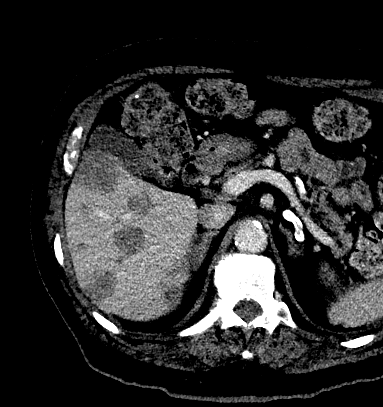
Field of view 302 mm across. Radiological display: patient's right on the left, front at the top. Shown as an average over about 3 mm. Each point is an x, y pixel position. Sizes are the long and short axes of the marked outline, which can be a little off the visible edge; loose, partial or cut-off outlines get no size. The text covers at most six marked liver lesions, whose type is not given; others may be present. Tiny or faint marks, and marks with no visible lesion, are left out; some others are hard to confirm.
CT of the upper abdomen with intravenous contrast, portal venous phase, transverse slice, liver window.
This slice shows at least seven marked areas, which belong to at least four liver lesions. (1) 38 by 35 mm rounded hypoattenuating, poorly enhancing mass lesion in the right lobe, at (98, 171). (2) Hypoattenuating lesion, 28 by 24 mm, in the right lobe, toward the back, at (98, 285). (3a) Hypoattenuating, poorly enhancing part, in the right liver lobe, at (129, 240). It is larger on the slices above. (3b) Hypoattenuating part, in the right liver lobe, at (141, 205). It is larger on the slices above. (3c) Oval poorly enhancing, hypoattenuating part, in the right liver lobe, toward the back, subcapsular, at (172, 293). This slice passes near its lower end. (3d) Hypoattenuating part, in the right liver lobe, posteriorly, at (181, 269). It is larger on the slices above. Lesion 1 measures about 55 HU against about 95 HU in the liver around it.